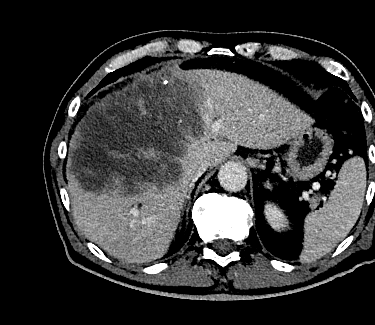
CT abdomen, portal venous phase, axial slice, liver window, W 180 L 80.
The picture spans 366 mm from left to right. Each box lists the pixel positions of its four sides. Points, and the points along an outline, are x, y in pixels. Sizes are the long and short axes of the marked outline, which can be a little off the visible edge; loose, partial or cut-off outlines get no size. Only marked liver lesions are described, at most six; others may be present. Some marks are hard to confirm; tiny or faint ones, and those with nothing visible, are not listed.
{"findings": "Poorly enhancing, hypoattenuating mass lesion mainly in the right lobe, about 154 by 108 mm.", "appearance": "It is hypoattenuating to the liver parenchyma by about 50 HU (40 versus 90 HU).", "position": "left=69, top=69, right=204, bottom=197.", "impression": "Poorly enhancing, hypoattenuating mass lesion mainly in the right lobe, 15.4 cm on this slice."}